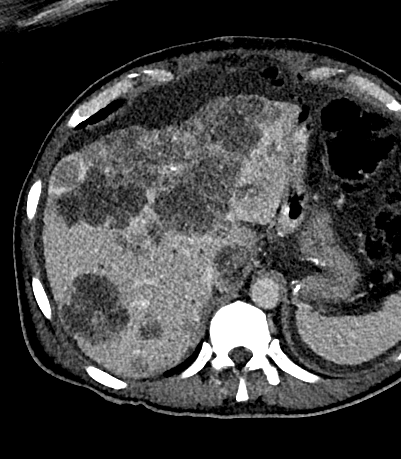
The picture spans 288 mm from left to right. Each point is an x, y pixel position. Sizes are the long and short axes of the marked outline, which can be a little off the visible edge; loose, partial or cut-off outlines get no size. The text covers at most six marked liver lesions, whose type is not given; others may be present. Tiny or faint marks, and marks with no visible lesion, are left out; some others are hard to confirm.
Portal venous liver CT, axial slice, liver window.
On this image: This slice shows nine marked areas, which belong to six liver lesions. (1a) Large hypoattenuating part in the liver, at (110, 191). (2) 5.2 x 4.7 cm rounded hypoattenuating, poorly enhancing mass lesion in the right lobe, posteriorly, at (94, 313). (1b) 4.7 x 4.1 cm poorly enhancing, hypoattenuating part in the left hepatic lobe, at (237, 125). (1c) 3.1 x 2.6 cm round hypoattenuating, poorly enhancing part in the liver, at (232, 263). (3) Ovoid poorly enhancing, hypoattenuating focal lesion, 1.7 x 1.2 cm, in the right lobe, posteriorly, at (152, 330). (1d) Hypoattenuating part in the right hepatic lobe, at (135, 247). Part 1a's attenuation is about 55 HU; the adjacent liver is about 100 HU. It is partially enhancing, ranging from about 25 to 90 HU. It could be a cluster of lesions or two adjacent lesions that have merged.
Summary: Multiple liver lesions in both lobes. All are hypoattenuating to the liver.